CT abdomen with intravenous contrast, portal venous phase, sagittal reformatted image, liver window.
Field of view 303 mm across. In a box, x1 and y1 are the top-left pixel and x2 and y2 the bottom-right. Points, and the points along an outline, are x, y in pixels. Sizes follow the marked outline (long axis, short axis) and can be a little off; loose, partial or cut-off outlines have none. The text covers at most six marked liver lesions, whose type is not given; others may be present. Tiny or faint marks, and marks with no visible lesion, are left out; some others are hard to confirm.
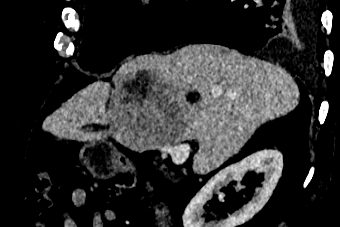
- Findings: This plane shows two marked liver lesions. (1) 75 by 73 mm rounded hypoattenuating lesion mostly in the right hepatic lobe, within x1=105 y1=69 x2=188 y2=149. (2) Round hypoattenuating focal lesion, 13 by 11 mm, in the right lobe, within x1=186 y1=91 x2=199 y2=103.
- Appearance: Lesion 1 measures about 75 HU against about 100 HU in the liver around it. It enhances only in part, measuring from about 35 to 95 HU.
- Impression: Two liver lesions in the right lobe, the largest 7.5 cm on this plane.